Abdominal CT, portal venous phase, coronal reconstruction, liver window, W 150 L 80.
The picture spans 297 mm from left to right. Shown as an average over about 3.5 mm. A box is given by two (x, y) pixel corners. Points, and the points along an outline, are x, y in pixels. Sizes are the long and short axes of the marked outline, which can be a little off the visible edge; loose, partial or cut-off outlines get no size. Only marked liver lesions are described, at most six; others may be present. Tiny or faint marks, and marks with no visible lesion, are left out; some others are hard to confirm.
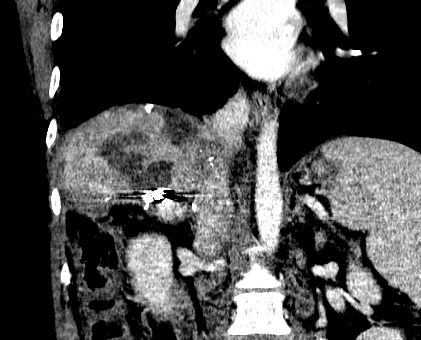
Two focal liver lesions are marked on this plane. (1) Lobulated poorly enhancing, hypoattenuating lesion in the liver, 56 by 37 mm overall, within (99, 128)-(171, 190). (2) 27 by 23 mm poorly enhancing, hypoattenuating focal lesion in the liver, subcapsular, within (163, 109)-(195, 145). Lesion 1's attenuation is about 45 HU; the adjacent liver is about 90 HU. Its outline is notched, as when neighboring lesions touch.